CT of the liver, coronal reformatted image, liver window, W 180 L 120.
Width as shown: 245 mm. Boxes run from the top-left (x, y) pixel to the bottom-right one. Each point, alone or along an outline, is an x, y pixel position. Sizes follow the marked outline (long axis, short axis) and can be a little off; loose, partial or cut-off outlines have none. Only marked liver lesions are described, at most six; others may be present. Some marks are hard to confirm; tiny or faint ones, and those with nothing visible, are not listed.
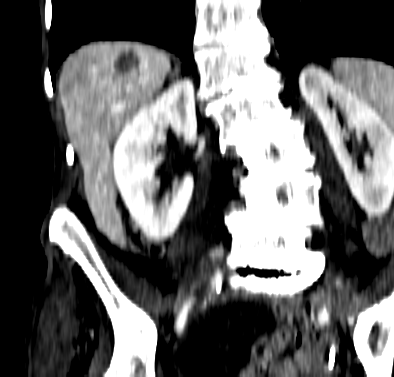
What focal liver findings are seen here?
A hypoattenuating lesion is seen in the right hepatic lobe; it measures about 1.6 x 1.5 cm on this plane.
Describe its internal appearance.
It measures about 80 HU against about 145 HU in the liver around it. It is well defined.
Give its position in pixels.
Its bounding box is (115, 52) to (138, 75).